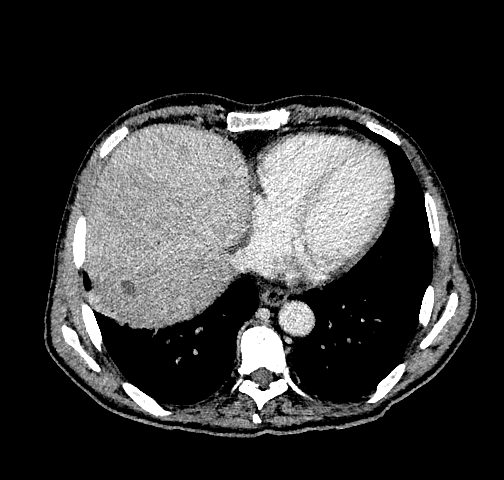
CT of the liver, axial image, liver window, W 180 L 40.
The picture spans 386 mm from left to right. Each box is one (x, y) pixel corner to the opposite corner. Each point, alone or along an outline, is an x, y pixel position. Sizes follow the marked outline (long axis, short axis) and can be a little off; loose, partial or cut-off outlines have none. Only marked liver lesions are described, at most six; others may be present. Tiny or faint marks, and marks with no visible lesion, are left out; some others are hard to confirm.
{"findings": "This slice shows at least two marked liver lesions. (1) 14 by 10 mm hypoattenuating lesion in the right lobe, within (121, 281) to (136, 295). (2) 6 mm hypoattenuating lesion in the left hepatic lobe, within (220, 179) to (227, 185). At this size, lesion 2 is too small to characterize.", "appearance": "Lesion 1's attenuation is about 25 HU; the adjacent liver is about 60 HU.", "impression": "Multiple liver lesions in both lobes, up to 1.4 cm here."}